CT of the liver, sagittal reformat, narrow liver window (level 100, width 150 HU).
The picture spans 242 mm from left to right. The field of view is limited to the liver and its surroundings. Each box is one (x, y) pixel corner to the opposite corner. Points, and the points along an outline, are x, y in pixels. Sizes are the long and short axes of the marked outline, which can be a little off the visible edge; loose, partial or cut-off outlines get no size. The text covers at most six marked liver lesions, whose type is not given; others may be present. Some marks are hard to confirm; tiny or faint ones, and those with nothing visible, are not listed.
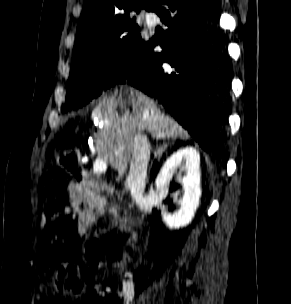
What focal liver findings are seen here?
There is a hypoattenuating lesion in the right hepatic lobe.
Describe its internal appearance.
It measures about 75 HU against about 105 HU in the liver around it.
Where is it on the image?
It lies at (127, 103).